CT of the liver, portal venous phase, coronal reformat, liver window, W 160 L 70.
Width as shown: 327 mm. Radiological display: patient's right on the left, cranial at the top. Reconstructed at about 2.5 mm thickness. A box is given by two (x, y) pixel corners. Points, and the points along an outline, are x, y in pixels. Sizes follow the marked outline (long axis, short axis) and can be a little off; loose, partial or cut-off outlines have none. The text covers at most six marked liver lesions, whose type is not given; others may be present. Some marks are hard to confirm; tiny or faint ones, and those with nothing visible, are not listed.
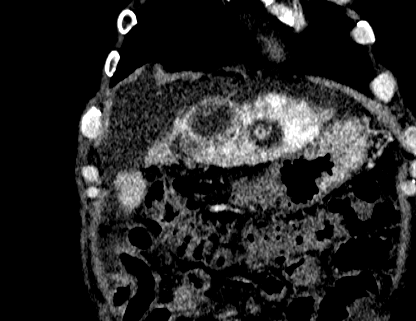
{"findings": "This plane shows at least two marked liver lesions. (1) Round hypoattenuating mass lesion, 3.6 x 3.1 cm, in the left lobe, within (189, 98)-(232, 139). (2) Round hypoattenuating lesion, 2.8 x 2.5 cm, in the left hepatic lobe, within (249, 118)-(282, 149).", "appearance": "Lesion 1 measures about 25 HU against about 85 HU in the liver around it.", "impression": "Multiple liver lesions in the left lobe, up to 3.6 cm here."}